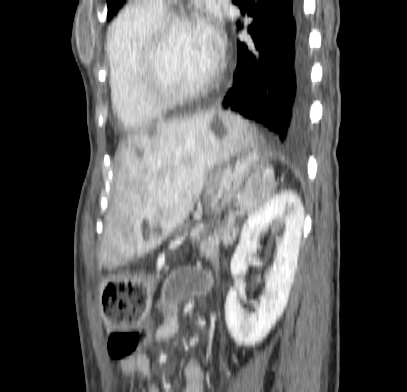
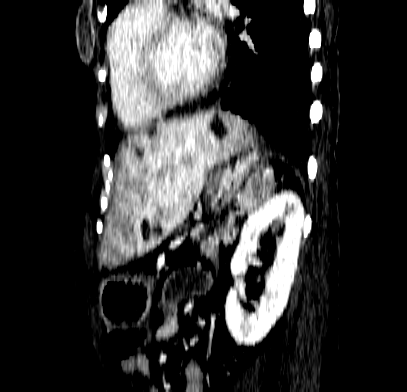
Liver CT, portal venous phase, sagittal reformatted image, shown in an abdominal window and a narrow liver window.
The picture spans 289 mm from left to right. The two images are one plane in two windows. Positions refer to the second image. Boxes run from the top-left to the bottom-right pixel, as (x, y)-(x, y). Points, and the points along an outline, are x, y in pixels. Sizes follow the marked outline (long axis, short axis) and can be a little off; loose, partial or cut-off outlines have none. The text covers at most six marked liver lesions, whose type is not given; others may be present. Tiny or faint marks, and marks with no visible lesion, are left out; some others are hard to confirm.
On this image: At least four marked liver lesions are seen on this plane. (1) Hypoattenuating lesion in the left liver lobe, at (151, 231). (2) Hypoattenuating, poorly enhancing focal lesion, 19 by 10 mm, in the liver, within (209, 114)-(225, 138). (3) Hypoattenuating lesion, 12 by 8 mm, in the left liver lobe, within (131, 143)-(143, 155). (4) Hypoattenuating focal lesion, in the left liver lobe, at (188, 159). Lesion 1 is hypoattenuating to the liver parenchyma by about 65 HU (85 versus 150 HU). It is well defined.
Summary: Multiple liver lesions. All are hypoattenuating to the liver.